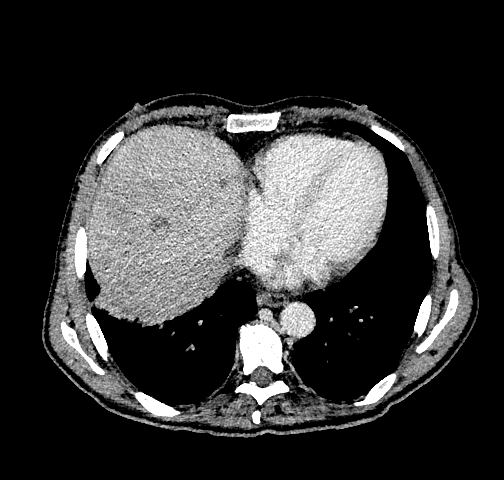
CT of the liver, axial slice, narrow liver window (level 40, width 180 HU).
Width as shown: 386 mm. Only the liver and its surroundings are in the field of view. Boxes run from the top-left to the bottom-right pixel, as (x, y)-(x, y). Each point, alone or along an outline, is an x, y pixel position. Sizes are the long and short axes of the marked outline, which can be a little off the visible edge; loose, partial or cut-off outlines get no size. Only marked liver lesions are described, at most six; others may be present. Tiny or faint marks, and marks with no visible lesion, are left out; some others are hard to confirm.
Findings: At least two marked liver lesions are seen on this slice. (1) Hypoattenuating lesion, 1.5 x 1.3 cm, in the right lobe, within (150, 215)-(169, 231). (2) 0.8 cm hypoattenuating lesion in the left hepatic lobe, within (219, 178)-(228, 186). At this size, lesion 2 is too small to characterize. Lesion 1's attenuation is about 40 HU; the adjacent liver is about 70 HU.
Conclusion: Multiple liver lesions in both lobes, up to 1.5 cm here.